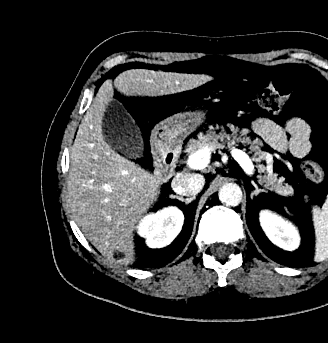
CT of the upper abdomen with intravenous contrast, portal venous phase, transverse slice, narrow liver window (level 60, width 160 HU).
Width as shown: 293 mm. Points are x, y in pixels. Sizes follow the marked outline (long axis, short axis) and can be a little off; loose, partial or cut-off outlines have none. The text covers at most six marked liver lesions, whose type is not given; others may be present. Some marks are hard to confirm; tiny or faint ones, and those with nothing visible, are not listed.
- Findings: A hypoattenuating lesion is seen in the right liver lobe; it measures about 11 by 9 mm on this slice.
- Appearance: Its attenuation is about 5 HU; the adjacent liver is about 65 HU. Its margin is well defined.
- Position: (118, 255).
- Impression: Hypoattenuating lesion, 1.1 cm, in the right liver lobe.